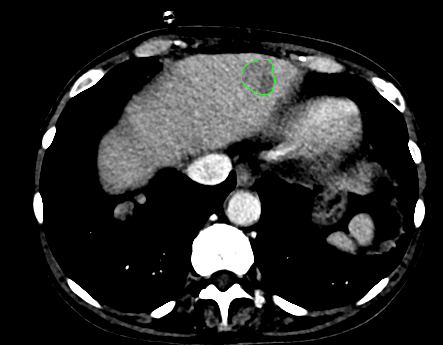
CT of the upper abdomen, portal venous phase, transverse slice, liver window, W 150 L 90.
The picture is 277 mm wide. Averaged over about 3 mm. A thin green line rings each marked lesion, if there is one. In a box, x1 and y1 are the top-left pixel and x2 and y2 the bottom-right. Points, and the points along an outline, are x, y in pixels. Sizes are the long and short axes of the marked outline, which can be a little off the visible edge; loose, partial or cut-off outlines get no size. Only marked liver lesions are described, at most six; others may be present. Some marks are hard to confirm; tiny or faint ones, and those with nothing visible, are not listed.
On this image: This slice shows a hypoattenuating focal lesion in the left lobe, about 2.2 x 2.1 cm. It measures about 85 HU against about 105 HU in the liver around it.
Conclusion: Hypoattenuating focal lesion in the left lobe, 2.2 cm on this slice.